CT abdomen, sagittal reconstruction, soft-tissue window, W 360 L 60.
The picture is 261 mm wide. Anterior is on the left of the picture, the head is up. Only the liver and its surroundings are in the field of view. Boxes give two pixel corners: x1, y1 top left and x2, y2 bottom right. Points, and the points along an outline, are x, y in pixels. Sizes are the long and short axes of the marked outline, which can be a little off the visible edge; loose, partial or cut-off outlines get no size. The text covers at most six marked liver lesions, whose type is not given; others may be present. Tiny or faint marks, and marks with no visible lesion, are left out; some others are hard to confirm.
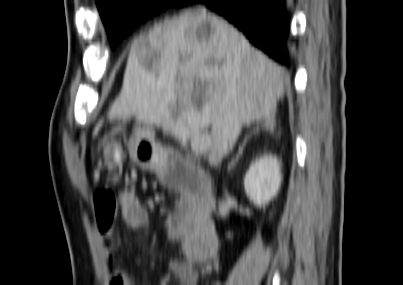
{"findings": "There is a large lobulated hypoattenuating lesion in the liver.", "appearance": "It is hypoattenuating to the liver parenchyma by about 25 HU (85 versus 110 HU). Its attenuation is heterogeneous, from about 45 to 115 HU. It could be a cluster of lesions or two adjacent lesions that have merged.", "position": "(186, 52).", "impression": "Large lobulated hypoattenuating lesion in the liver on this plane."}